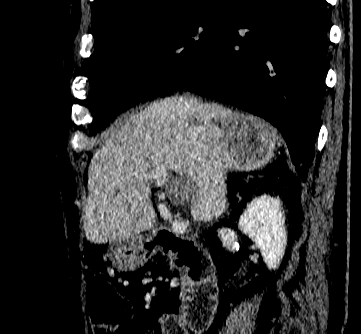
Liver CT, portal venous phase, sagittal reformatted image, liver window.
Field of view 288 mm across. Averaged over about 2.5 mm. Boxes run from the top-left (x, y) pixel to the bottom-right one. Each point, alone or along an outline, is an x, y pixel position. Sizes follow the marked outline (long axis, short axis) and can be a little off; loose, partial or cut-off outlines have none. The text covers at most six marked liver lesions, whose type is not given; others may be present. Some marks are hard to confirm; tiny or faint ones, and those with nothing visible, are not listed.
Findings: This plane shows three marked areas, which belong to two liver lesions. (1a) Hypoattenuating part, in the right liver lobe, toward the back, at (240, 134). (2) 3.0 x 2.6 cm poorly enhancing, hypoattenuating lesion mostly in the right hepatic lobe, within (163, 176) to (195, 212). (1b) 0.6 cm hypoattenuating part in the right hepatic lobe, within (191, 118) to (198, 123). Part 1a is hypoattenuating to the liver parenchyma by about 20 HU (55 versus 75 HU).
Impression: Multiple liver lesions in the right lobe. All are hypoattenuating to the liver.